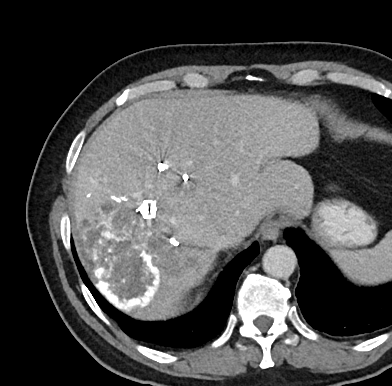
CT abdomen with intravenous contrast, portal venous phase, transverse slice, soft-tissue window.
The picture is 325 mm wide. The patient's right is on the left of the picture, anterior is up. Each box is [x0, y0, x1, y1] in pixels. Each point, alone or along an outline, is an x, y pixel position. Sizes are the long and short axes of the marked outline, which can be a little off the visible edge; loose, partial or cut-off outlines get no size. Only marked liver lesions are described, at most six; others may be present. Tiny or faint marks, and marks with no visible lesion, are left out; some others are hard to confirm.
FINDINGS: This slice shows a large heterogeneous lesion in the right lobe, subcapsular. It is heterogeneous, ranging from about 40 to 240 HU. It contains markedly hyperattenuating material (over 300 HU) at (103, 286). Position: (137, 269).
Impression: Large heterogeneous lesion in the right lobe.